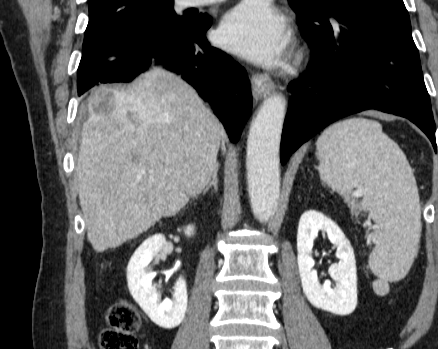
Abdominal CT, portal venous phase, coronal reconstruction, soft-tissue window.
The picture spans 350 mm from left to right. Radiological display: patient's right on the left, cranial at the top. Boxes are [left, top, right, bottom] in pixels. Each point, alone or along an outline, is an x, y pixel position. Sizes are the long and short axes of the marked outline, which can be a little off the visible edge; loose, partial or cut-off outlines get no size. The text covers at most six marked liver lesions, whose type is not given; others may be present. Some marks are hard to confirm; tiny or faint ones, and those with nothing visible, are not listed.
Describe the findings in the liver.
This plane shows two marked liver lesions. (1) Rounded poorly enhancing, hypoattenuating lesion, 2.3 x 2.0 cm, in the right liver lobe, outline 100,90 112,91 114,95 114,108 111,113 106,115 96,114 93,112 92,109 93,95. (2) Hypoattenuating lesion in the right hepatic lobe, at (113, 125).
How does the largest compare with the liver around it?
Lesion 1's attenuation is about 60 HU; the adjacent liver is about 115 HU.